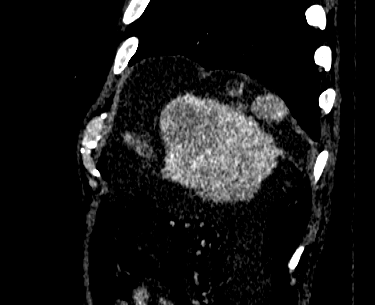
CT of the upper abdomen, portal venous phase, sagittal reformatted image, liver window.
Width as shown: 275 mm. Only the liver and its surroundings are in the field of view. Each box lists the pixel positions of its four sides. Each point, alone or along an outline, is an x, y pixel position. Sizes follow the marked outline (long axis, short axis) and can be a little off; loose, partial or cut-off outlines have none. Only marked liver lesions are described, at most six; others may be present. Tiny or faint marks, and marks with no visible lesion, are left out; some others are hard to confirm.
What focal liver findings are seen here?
Two marked liver lesions are seen on this plane. (1) Rounded hypoattenuating lesion, 50 by 46 mm, in the right liver lobe, within left=162, top=98, right=225, bottom=165. (2) Hypoattenuating lesion, in the right liver lobe, subcapsular, at (235, 83). Only its margin lies in this plane.
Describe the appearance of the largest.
Lesion 1's attenuation is about 85 HU; the adjacent liver is about 105 HU.